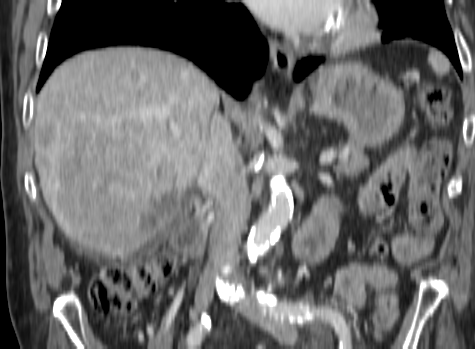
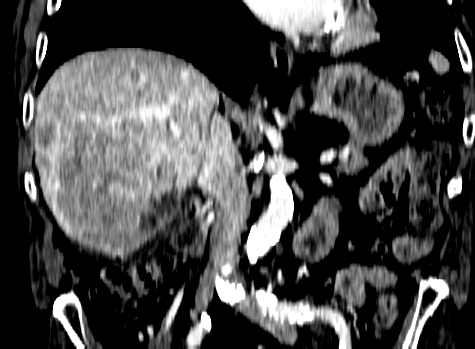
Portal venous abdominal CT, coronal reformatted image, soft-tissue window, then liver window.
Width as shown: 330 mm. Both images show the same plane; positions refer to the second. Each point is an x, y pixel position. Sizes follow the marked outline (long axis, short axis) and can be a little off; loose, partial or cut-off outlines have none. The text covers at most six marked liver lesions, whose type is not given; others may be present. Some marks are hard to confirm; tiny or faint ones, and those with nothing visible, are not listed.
Findings: One marked liver lesion appears as at least two separate parts on this plane. (1a) Large hypoattenuating part in the right lobe, at (111, 196). (1b) Ovoid hypoattenuating part, 1.6 x 1.2 cm, in the right liver lobe, at (46, 133). Part 1a is hypoattenuating to the liver parenchyma by about 25 HU (85 versus 110 HU). It enhances unevenly, from about 45 to 110 HU.